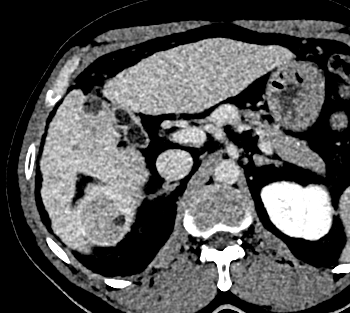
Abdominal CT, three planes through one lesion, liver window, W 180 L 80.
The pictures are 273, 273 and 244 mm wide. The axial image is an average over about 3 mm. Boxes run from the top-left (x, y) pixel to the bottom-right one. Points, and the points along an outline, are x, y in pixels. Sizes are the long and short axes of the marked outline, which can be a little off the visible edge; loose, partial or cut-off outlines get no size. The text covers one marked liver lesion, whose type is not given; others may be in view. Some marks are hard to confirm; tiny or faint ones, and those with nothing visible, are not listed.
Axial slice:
Rounded hypoattenuating lesion in the right hepatic lobe, toward the front, about 16 by 15 mm. It is hypoattenuating to the liver parenchyma by about 65 HU (35 versus 100 HU). It is well defined. Its outline runs through 90,96 98,98 102,103 102,108 95,114 86,112 83,108 84,101.
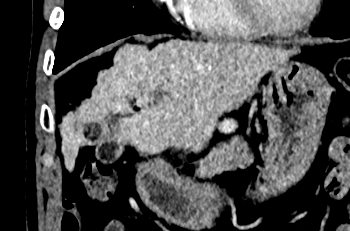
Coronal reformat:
16 by 15 mm. Its outline runs through 88,122 98,123 101,127 102,131 98,139 90,140 84,136 83,126 85,123.
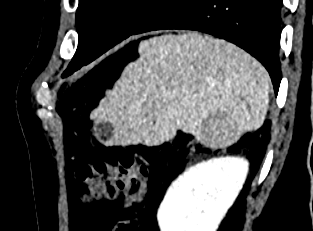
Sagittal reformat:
16 by 15 mm. Its edge follows 100,122 109,122 112,124 113,135 110,139 103,140 99,138 96,131 96,126.
Impression: The lesion spans 16 mm transverse, 15 mm anteroposterior and 15 mm craniocaudal, volume about 1.8 mL.